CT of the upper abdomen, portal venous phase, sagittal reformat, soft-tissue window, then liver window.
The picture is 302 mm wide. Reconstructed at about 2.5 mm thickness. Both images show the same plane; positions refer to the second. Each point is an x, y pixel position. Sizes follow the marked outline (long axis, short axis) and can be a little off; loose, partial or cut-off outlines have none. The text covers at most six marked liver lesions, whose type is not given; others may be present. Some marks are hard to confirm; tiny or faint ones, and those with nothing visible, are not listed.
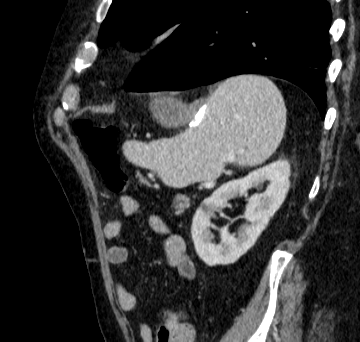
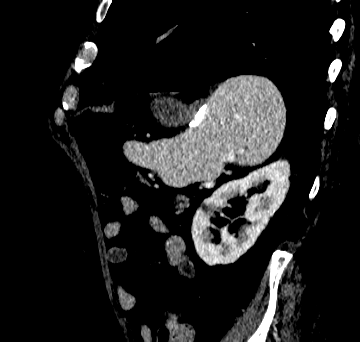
- Findings: There is a mass in the left lobe, measuring about 35 by 25 mm.
- Position: It lies at (169, 112).
- Impression: Mass, 3.5 cm, in the left lobe.